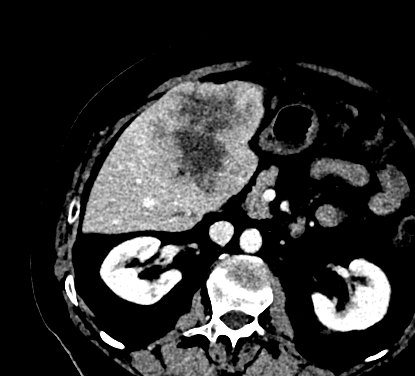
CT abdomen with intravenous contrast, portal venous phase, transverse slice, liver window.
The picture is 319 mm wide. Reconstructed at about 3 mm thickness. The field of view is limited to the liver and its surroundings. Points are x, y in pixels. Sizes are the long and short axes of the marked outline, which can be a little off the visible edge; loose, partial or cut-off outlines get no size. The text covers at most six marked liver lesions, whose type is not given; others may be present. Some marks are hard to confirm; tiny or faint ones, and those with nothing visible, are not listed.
There is a hypoattenuating lesion mainly in the left lobe, measuring about 86 x 74 mm overall. Its attenuation is about 55 HU; the adjacent liver is about 95 HU. It is partially enhancing, ranging from about 25 to 90 HU. It may consist of adjoining lesions.